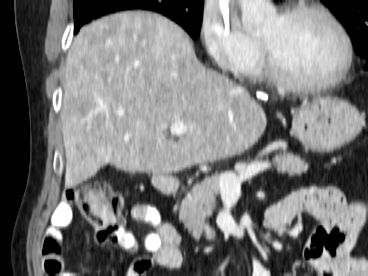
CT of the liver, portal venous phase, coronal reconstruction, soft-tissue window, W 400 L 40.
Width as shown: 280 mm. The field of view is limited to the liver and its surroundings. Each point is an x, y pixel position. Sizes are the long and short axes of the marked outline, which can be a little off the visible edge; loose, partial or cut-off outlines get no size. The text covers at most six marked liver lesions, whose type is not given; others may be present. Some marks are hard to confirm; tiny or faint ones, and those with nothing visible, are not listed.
{"findings": "A hypoattenuating lesion is seen in the right liver lobe.", "appearance": "It measures about 100 HU against about 125 HU in the liver around it.", "position": "(93, 38).", "impression": "Hypoattenuating lesion in the right liver lobe."}